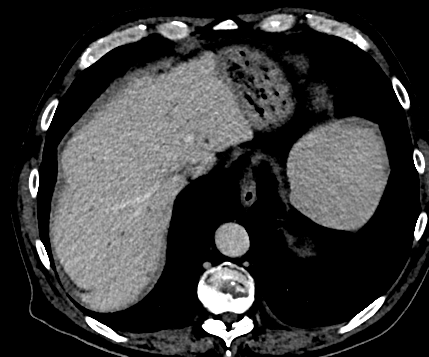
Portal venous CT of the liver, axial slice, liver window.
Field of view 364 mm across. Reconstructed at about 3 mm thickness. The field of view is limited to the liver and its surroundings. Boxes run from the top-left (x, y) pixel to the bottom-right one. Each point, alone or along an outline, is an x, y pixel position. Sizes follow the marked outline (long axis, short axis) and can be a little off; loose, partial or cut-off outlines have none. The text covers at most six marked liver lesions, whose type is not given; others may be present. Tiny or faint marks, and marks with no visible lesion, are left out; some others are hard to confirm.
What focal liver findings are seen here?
Two focal liver lesions are marked on this slice. (1) Hypoattenuating lesion, 5 mm, in the left liver lobe, within (204, 138) to (209, 143). (2) Hypoattenuating focal lesion, 3 mm, in the right hepatic lobe, within (121, 232) to (123, 234). Both are too small to characterize.